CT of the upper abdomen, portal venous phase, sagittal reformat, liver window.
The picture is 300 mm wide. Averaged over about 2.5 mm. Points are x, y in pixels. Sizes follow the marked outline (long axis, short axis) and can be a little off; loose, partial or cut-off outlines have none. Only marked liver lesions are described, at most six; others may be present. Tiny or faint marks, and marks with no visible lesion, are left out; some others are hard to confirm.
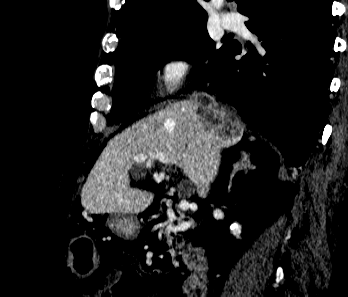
A hypoattenuating lesion is seen in the liver. Its attenuation is about 70 HU; the adjacent liver is about 105 HU. Position: (225, 126).